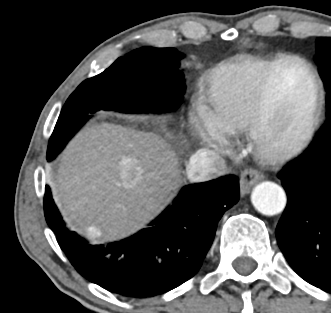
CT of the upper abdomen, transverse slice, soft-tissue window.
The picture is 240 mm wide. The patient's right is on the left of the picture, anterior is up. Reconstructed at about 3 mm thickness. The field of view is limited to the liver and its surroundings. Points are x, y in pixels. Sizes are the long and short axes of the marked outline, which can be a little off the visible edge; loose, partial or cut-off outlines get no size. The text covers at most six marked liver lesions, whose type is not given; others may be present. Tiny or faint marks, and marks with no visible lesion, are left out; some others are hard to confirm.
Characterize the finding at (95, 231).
Round hyperattenuating lesion in the right hepatic lobe, posteriorly, about 1.0 x 1.0 cm. Its attenuation is about 140 HU; the adjacent liver is about 65 HU.
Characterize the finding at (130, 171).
Hyperattenuating focal lesion in the right hepatic lobe, about 2.3 x 1.9 cm. It is hyperattenuating to the liver parenchyma by about 35 HU (110 versus 75 HU). It is heterogeneous, ranging from about 80 to 135 HU.